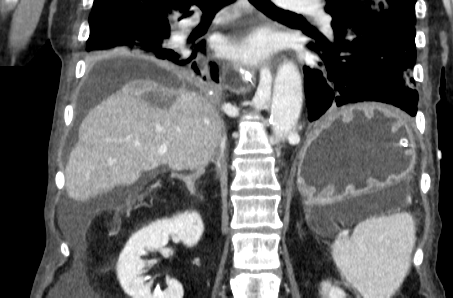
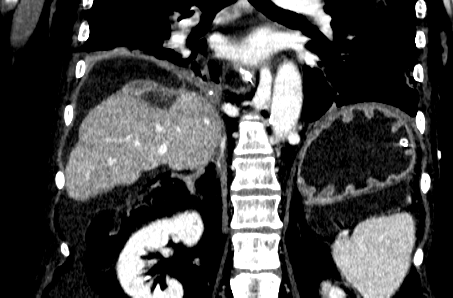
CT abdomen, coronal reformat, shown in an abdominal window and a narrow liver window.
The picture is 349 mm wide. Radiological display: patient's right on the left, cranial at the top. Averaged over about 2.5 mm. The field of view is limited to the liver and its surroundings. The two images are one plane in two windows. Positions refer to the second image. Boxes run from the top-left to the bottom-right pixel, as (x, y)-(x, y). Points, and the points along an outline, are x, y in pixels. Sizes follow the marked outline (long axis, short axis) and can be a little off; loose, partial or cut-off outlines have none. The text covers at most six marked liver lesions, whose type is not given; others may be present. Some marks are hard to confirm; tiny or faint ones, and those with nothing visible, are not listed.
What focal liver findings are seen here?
This plane shows a hypoattenuating mass in the right hepatic lobe, about 37 x 19 mm.
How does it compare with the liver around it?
It is hypoattenuating to the liver parenchyma by about 55 HU (60 versus 115 HU). Its attenuation is heterogeneous, from about 35 to 95 HU.
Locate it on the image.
Its bounding box is (131, 82)-(177, 108).